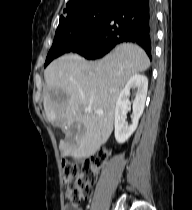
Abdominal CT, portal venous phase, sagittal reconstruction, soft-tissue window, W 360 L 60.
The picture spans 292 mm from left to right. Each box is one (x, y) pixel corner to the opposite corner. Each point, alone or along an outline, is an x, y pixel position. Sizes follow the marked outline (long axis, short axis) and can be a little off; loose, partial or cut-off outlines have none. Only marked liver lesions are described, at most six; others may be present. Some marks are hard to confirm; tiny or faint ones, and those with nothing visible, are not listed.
FINDINGS: One marked liver lesion appears as two separate parts on this plane. (1a) Hypoattenuating part, 51 x 41 mm overall, in the liver, outline 58,117 63,118 66,122 67,126 70,125 74,121 78,121 81,122 85,127 86,130 85,133 78,140 75,145 70,146 68,145 65,141 66,134 64,129 61,126 54,124 55,119. (1b) Hypoattenuating part, 39 x 33 mm, in the liver, outline 48,88 61,88 62,89 64,89 64,90 68,93 69,99 67,103 64,106 64,107 61,108 59,110 59,111 56,111 53,106 49,104 50,103 50,98 47,94 47,89. Part 1a's attenuation is about 70 HU; the adjacent liver is about 105 HU. Its outline is notched, as when neighboring lesions touch.